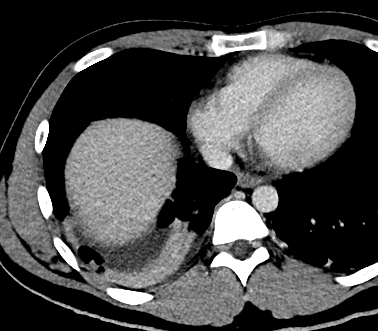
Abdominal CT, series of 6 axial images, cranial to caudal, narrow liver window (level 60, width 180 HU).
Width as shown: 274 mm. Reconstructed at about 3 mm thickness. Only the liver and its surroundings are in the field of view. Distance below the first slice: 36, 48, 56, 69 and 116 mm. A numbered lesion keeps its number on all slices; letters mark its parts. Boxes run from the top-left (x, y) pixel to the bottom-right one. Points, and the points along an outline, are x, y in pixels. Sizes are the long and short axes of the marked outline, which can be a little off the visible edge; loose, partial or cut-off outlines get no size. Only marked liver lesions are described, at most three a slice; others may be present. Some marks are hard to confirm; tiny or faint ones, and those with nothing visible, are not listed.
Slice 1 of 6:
No liver lesion is outlined on this slice. The liver measures about 85 HU.
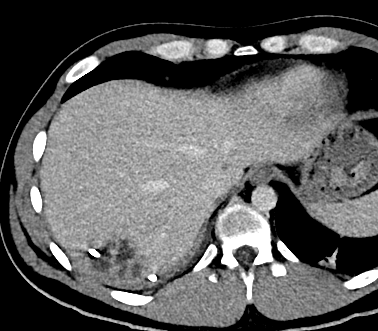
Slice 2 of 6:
(1) A round hypoattenuating lesion is seen in the right liver lobe, toward the back; it measures about 37 x 34 mm on this slice. It is hypoattenuating to the liver parenchyma by about 35 HU (40 versus 75 HU). Its attenuation is heterogeneous, from about 15 to 70 HU. It lies within (91, 237) to (142, 282).
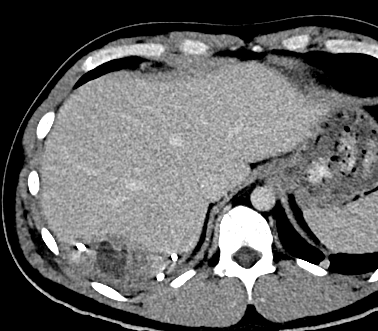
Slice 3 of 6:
(1) There is a hypoattenuating lesion in the right liver lobe, posteriorly, measuring about 47 x 34 mm. It measures about 45 HU against about 80 HU in the liver around it. Its attenuation is heterogeneous, from about 10 to 70 HU. Its bounding box is (92, 233) to (149, 287).
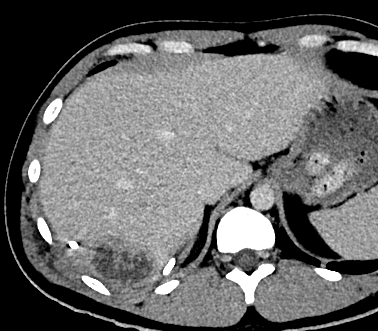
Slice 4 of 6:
(1) This slice shows an ovoid hypoattenuating lesion in the right hepatic lobe, toward the back, about 44 x 34 mm. Its attenuation is about 35 HU; the adjacent liver is about 75 HU. Position: (92, 235) to (152, 284).
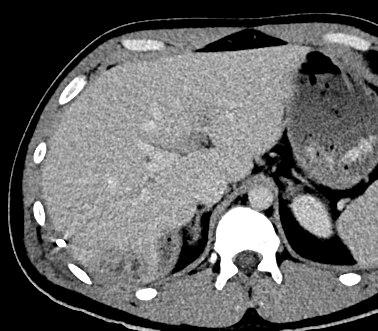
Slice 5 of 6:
Two focal liver lesions are marked on this slice. (2) Hypoattenuating lesion, 33 x 20 mm, in the right hepatic lobe, posteriorly, subcapsular, within (154, 229) to (180, 273). (1) Slightly hypoattenuating mass in the right hepatic lobe, toward the back, at (118, 262). Lesion 2 is hypoattenuating to the liver parenchyma by about 25 HU (55 versus 80 HU).
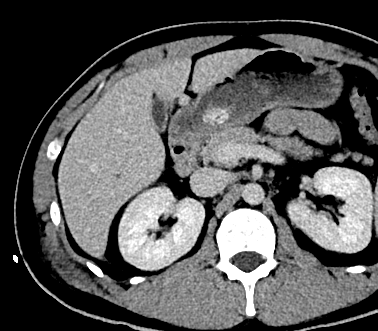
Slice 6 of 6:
(3) There is a hypoattenuating focal lesion in the right lobe, measuring about 4 mm. It is too small to characterize. Location on the image: (115, 174) to (120, 177).
Impression: Three liver lesions are marked in the scan in the right lobe.